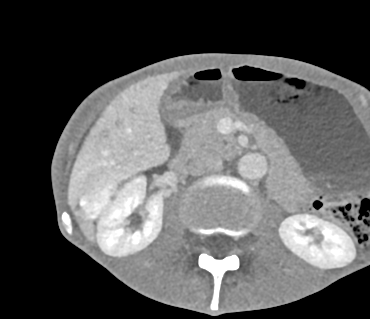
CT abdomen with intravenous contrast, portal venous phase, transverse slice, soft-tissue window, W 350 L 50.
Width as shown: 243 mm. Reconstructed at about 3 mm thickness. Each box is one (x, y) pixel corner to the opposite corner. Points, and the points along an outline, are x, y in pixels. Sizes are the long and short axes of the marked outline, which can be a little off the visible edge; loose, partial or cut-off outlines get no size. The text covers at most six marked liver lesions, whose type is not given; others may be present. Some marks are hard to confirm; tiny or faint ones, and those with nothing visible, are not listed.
On this image: Oval hyperattenuating lesion in the right lobe. It is larger on the slices above. Its attenuation is about 180 HU; the adjacent liver is about 135 HU. Location on the image: (92, 205).
Summary: Oval hyperattenuating lesion in the right lobe.